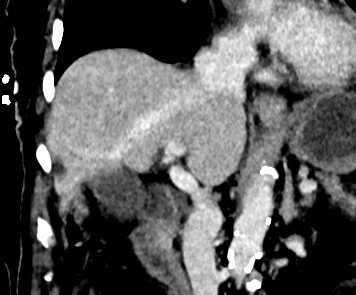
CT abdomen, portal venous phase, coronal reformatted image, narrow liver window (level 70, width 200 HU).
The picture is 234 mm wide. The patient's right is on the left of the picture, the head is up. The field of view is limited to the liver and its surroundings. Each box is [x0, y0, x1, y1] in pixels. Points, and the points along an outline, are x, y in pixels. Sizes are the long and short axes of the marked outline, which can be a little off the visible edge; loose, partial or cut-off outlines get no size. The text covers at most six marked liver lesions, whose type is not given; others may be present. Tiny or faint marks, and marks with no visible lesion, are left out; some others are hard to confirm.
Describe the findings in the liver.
This plane shows an oval hypoattenuating focal lesion in the right liver lobe, about 1.2 x 0.9 cm.
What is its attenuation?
Its attenuation is about 15 HU; the adjacent liver is about 100 HU. It is well defined.
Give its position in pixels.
Its bounding box is [53, 161, 66, 178].